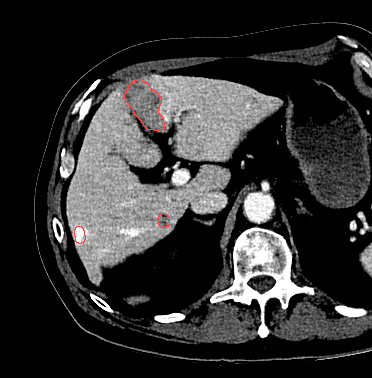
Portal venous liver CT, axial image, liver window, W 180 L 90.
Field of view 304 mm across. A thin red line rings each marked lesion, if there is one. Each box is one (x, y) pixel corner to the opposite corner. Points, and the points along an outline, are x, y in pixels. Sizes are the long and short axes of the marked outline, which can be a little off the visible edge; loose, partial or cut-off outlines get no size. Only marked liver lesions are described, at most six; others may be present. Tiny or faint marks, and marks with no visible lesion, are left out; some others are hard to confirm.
This slice shows three marked liver lesions. (1) 44 by 24 mm hypoattenuating mass mainly in the right lobe, at (145, 102). (2) Ovoid hyperattenuating lesion, 13 by 7 mm, in the right hepatic lobe, at (79, 233). (3) 11 by 9 mm round hypoattenuating lesion in the right lobe, at (163, 220). Lesion 1 is hypoattenuating to the liver parenchyma by about 25 HU (90 versus 115 HU).